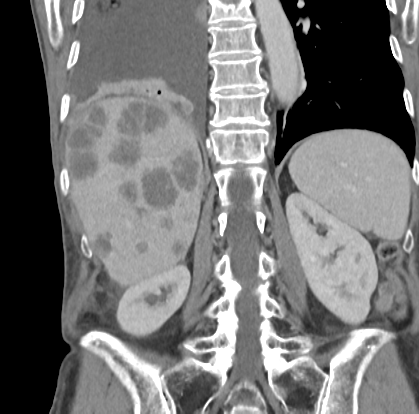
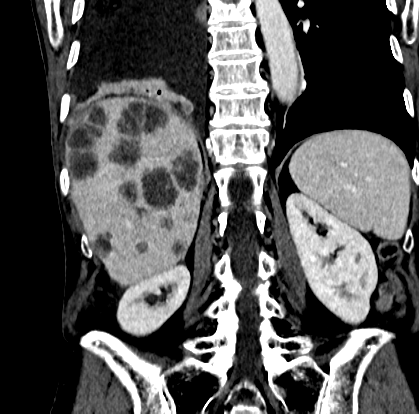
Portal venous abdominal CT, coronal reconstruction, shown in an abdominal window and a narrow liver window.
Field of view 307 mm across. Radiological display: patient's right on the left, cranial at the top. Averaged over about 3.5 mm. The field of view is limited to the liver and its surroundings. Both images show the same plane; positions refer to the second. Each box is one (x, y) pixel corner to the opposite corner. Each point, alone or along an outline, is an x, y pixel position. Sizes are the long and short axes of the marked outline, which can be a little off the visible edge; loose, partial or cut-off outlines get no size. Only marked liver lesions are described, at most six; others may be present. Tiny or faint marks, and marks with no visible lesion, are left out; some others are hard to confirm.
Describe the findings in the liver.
There are seven marked areas on this plane; they are parts of five liver lesions. (1a) Lobulated hypoattenuating part, 6.2 x 3.2 cm overall, mostly in the right hepatic lobe, outline 185,152 192,153 198,162 199,171 197,182 192,189 181,189 169,208 154,209 141,200 130,202 121,196 119,188 126,180 138,180 147,169 158,167 168,169 172,166 173,161. (1b) Lobulated hypoattenuating, poorly enhancing part in the right lobe, 5.6 x 3.2 cm overall, outline 135,100 159,102 168,111 168,121 160,129 154,131 153,133 143,134 138,139 140,150 139,159 132,168 130,168 129,170 125,170 114,161 112,161 109,157 109,154 122,137 117,127 121,112 129,102. (1c) Poorly enhancing, hypoattenuating part, 5.8 x 2.5 cm, in the right hepatic lobe, outline 93,102 94,104 101,106 107,117 106,125 96,149 98,167 93,175 87,176 83,179 75,179 72,178 69,174 71,168 70,158 67,155 67,145 72,138 69,131 71,123 82,110 82,106 90,106. (2) Hypoattenuating, poorly enhancing focal lesion in the right liver lobe, at (101, 243). (3) Rounded hypoattenuating, poorly enhancing focal lesion, 1.1 x 1.0 cm, in the right hepatic lobe, outline 177,240 180,240 185,244 185,250 182,254 175,254 172,250 173,243. (4) 0.9 cm hypoattenuating focal lesion in the right lobe, outline 138,243 146,244 147,249 145,252 139,252 136,247.
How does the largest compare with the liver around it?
Part 1a measures about 40 HU against about 100 HU in the liver around it. It enhances only in part, measuring from about 25 to 85 HU. It could be a cluster of lesions or two adjacent lesions that have merged. Its margin is well defined.